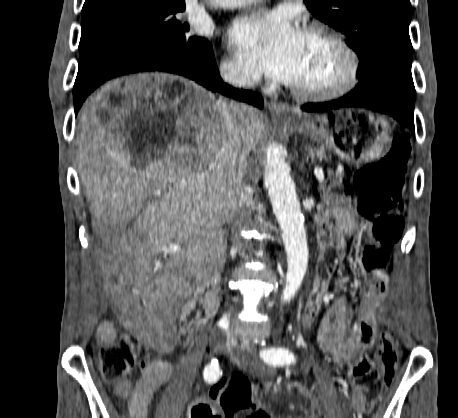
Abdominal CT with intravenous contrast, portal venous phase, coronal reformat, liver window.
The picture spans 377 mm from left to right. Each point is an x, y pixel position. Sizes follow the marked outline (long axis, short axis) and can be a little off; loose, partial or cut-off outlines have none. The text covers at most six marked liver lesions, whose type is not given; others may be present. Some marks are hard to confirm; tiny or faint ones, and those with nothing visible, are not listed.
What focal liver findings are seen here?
A hypoattenuating mass lesion is seen mostly in the right hepatic lobe; it measures about 11.0 x 8.6 cm on this plane.
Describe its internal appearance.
It measures about 60 HU against about 90 HU in the liver around it. It is partially enhancing, ranging from about 20 to 90 HU.